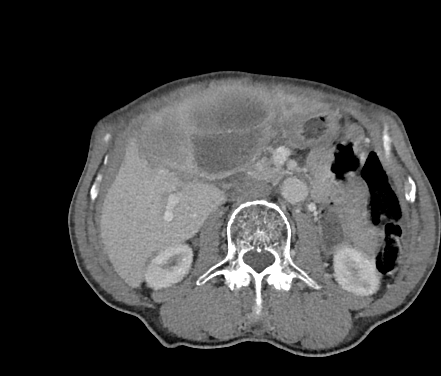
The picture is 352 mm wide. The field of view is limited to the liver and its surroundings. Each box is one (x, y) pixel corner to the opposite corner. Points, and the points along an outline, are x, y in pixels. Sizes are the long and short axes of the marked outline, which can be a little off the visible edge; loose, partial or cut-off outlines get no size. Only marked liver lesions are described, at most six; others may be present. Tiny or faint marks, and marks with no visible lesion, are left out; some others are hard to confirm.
Portal venous abdominal CT, axial image, soft-tissue window.
- Findings: This slice shows a large hypoattenuating, poorly enhancing mass in the liver.
- Appearance: It measures about 50 HU against about 80 HU in the liver around it. Its outline is notched, as when neighboring lesions touch.
- Position: (227, 133).
- Impression: Large hypoattenuating, poorly enhancing mass in the liver on this slice.